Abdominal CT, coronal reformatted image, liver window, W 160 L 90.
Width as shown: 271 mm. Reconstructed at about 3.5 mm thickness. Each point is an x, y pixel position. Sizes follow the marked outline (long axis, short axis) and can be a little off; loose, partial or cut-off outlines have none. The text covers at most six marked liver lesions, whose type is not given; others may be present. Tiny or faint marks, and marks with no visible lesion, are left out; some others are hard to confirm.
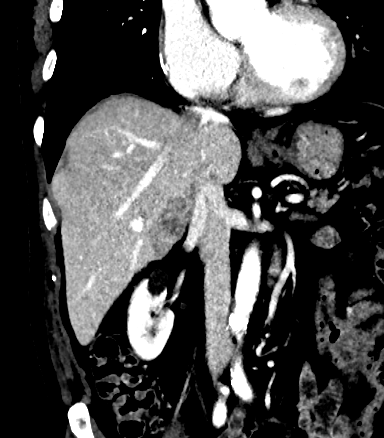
FINDINGS: Hypoattenuating lesion in the right hepatic lobe, about 4.1 x 2.1 cm. Its attenuation is about 95 HU; the adjacent liver is about 120 HU.
IMPRESSION: Hypoattenuating lesion, 4.1 cm, in the right hepatic lobe.